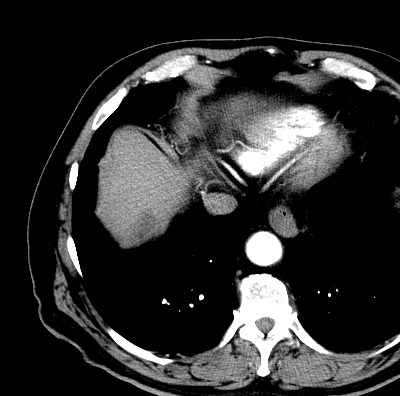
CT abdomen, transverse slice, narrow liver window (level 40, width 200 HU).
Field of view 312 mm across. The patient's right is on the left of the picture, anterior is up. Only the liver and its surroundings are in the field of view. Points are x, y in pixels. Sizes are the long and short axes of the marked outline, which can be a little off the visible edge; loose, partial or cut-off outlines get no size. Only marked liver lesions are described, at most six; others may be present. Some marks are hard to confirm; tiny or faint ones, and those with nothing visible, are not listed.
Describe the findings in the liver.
This slice shows a hypoattenuating lesion in the right liver lobe, about 2.1 x 1.8 cm.
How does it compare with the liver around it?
It is hypoattenuating to the liver parenchyma by about 25 HU (30 versus 55 HU).